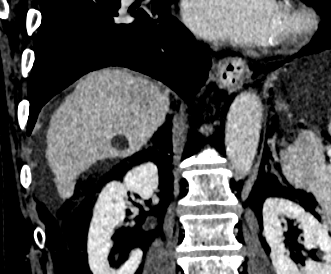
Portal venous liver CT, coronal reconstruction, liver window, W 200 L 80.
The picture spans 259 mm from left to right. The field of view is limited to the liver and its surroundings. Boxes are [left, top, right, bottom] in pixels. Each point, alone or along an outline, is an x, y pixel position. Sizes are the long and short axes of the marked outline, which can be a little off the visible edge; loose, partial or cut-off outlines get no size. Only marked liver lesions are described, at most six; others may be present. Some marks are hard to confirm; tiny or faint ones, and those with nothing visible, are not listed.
{"findings": "This plane shows a hypoattenuating lesion in the right liver lobe, about 15 x 12 mm.", "appearance": "Its attenuation is about 15 HU; the adjacent liver is about 95 HU. Its margin is well defined.", "position": "Its bounding box is [110, 134, 128, 150].", "impression": "Hypoattenuating lesion in the right liver lobe, 1.5 cm on this plane."}